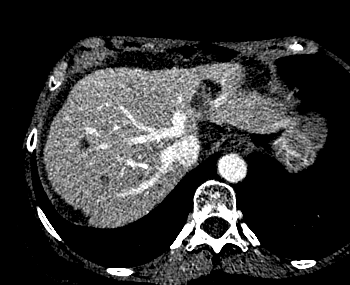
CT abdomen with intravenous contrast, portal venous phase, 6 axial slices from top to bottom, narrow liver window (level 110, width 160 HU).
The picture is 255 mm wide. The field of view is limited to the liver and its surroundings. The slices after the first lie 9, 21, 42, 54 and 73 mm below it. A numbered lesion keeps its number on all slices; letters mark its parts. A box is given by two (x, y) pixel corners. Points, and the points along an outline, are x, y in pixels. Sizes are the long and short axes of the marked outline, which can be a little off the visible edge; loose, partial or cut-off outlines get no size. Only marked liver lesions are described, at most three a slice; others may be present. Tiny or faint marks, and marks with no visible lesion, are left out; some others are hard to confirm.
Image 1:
Three marked liver lesions are seen on this slice. (1) Oval hypoattenuating lesion, 2.6 x 1.6 cm, mainly in the left lobe, within (190, 79)-(220, 113). (2) Hypoattenuating lesion, 0.8 cm, in the right hepatic lobe, within (79, 139)-(88, 149). (3) 0.7 x 0.5 cm hypoattenuating lesion in the right liver lobe, within (101, 176)-(108, 182). Lesions 2 and 3 are too small to characterize. Lesion 1's attenuation is about 70 HU; the adjacent liver is about 120 HU. It enhances only in part, measuring from about 30 to 100 HU.
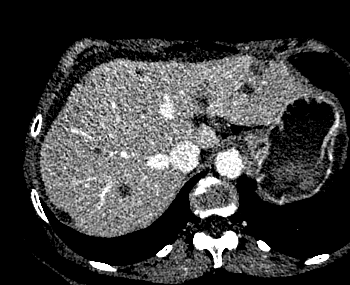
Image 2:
Seven focal liver lesions are marked on this slice. (1) Hypoattenuating focal lesion in the liver, at (202, 99). This slice passes near its lower end. (4) Rounded hypoattenuating lesion, in the left hepatic lobe, at (258, 68). This slice passes near its upper end. (5) Hypoattenuating focal lesion, 1.0 x 0.9 cm, in the right lobe, posteriorly, within (118, 184)-(130, 196). Lesion 1 measures about 75 HU against about 120 HU in the liver around it.
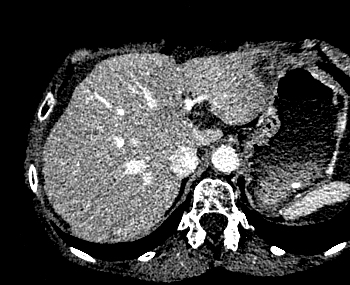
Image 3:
(4) There is a hypoattenuating focal lesion in the left hepatic lobe, measuring about 2.4 x 2.1 cm. It measures about 70 HU against about 105 HU in the liver around it. Its bounding box is (252, 54)-(280, 84).
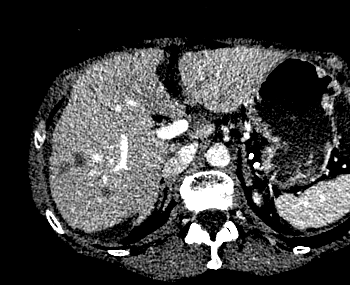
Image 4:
Three focal liver lesions are marked on this slice. (6) 1.0 x 0.9 cm hypoattenuating focal lesion in the right liver lobe, within (74, 154)-(85, 165). (7) Hypoattenuating lesion, 0.9 cm, in the right liver lobe, within (58, 163)-(69, 172). (8) 0.8 cm hypoattenuating lesion in the right hepatic lobe, toward the back, within (102, 188)-(111, 196). Lesion 8 is too small to characterize. Lesion 6 measures about 70 HU against about 120 HU in the liver around it.
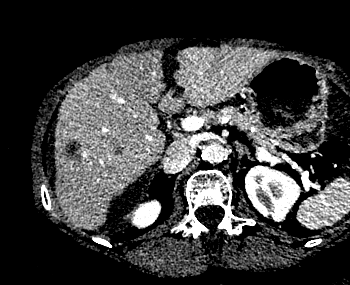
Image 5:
Two focal liver lesions are marked on this slice. (9) 1.5 x 1.3 cm round hypoattenuating focal lesion in the right hepatic lobe, within (64, 141)-(81, 160). (10) 0.6 cm hypoattenuating focal lesion in the right lobe, within (115, 147)-(122, 153). At this size, lesion 10 is too small to characterize. Lesion 9's attenuation is about 70 HU; the adjacent liver is about 120 HU.
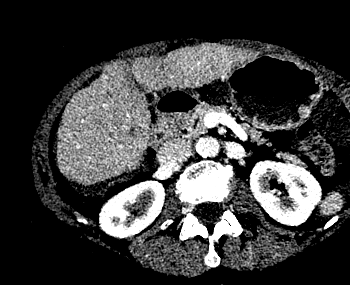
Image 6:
(11) This slice shows a hypoattenuating focal lesion in the right liver lobe. This slice passes near its upper end. Location on the image: (132, 130).
Impression: More than 15 liver lesions are marked in the scan in both lobes. The largest by volume has a longest axial diameter of 24 mm over all slices, spans 27 mm from top to bottom and holds about 5.7 mL.